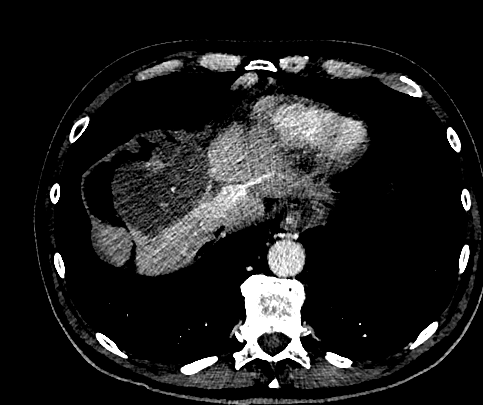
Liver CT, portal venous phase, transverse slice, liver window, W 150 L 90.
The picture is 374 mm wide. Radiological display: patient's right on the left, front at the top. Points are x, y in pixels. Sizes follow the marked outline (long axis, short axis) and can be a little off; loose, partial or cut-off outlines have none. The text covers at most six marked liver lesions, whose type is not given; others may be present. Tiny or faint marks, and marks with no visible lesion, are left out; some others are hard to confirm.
{"findings": "A hypoattenuating, poorly enhancing mass is seen mostly in the right hepatic lobe, abutting the liver capsule; it measures about 83 x 65 mm on this slice.", "appearance": "It measures about 45 HU against about 95 HU in the liver around it.", "impression": "Hypoattenuating, poorly enhancing mass mostly in the right hepatic lobe, up to 8.3 cm here."}